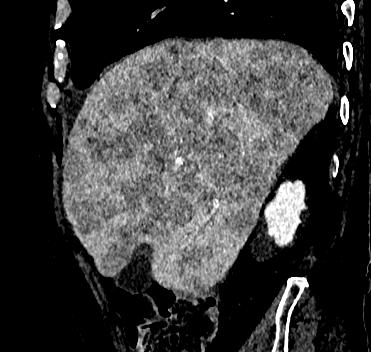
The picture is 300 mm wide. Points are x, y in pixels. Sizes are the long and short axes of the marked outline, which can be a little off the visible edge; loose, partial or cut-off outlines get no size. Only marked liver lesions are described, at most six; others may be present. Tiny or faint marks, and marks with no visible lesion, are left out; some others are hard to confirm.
Portal venous liver CT, sagittal reformatted image, liver window.
There are at least nine marked areas on this plane; they are parts of at least two liver lesions. (1a) Large mildly hypoattenuating part, in the right hepatic lobe, at (277, 90). (1b) Large hypoattenuating part mostly in the right hepatic lobe, at (107, 143). (1c) Large hypoattenuating part mainly in the right lobe, at (167, 211). (1d) Hypoattenuating part, 31 by 20 mm, in the right liver lobe, at (190, 260). (1e) Lobulated hypoattenuating part in the right liver lobe, at (160, 157). (1f) 26 by 17 mm ovoid mildly hypoattenuating part in the liver, at (73, 167). Part 1a's attenuation is about 75 HU; the adjacent liver is about 90 HU. Its outline is notched, as when neighboring lesions touch.